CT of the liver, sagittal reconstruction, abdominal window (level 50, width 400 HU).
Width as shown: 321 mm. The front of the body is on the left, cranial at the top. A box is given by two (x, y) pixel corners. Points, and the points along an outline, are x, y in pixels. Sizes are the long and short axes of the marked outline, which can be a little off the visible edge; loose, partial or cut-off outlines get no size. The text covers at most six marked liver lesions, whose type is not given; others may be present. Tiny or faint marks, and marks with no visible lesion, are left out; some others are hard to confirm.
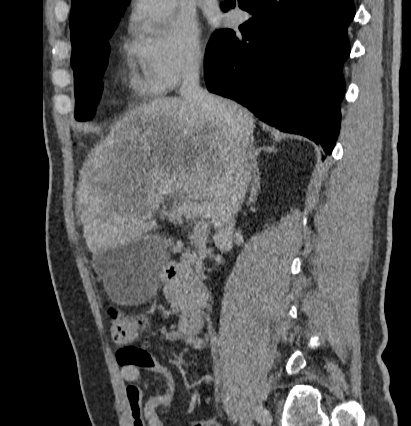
FINDINGS: There is a large hypoattenuating lesion in the liver. Its attenuation is about 40 HU; the adjacent liver is about 75 HU. Its outline is notched, as when neighboring lesions touch. Position: (146, 148).
Conclusion: Large hypoattenuating lesion in the liver.